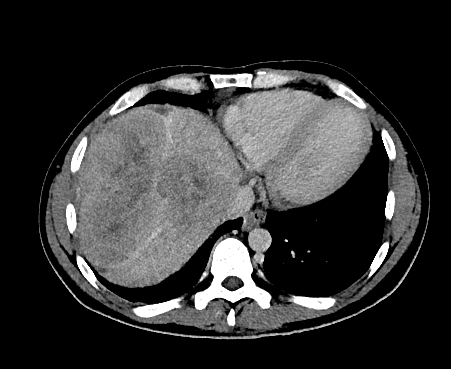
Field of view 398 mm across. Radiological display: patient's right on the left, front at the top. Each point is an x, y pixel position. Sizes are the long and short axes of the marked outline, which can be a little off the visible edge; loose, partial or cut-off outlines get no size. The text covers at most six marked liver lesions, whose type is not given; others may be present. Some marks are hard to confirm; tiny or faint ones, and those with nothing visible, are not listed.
CT abdomen, axial slice, liver window, W 180 L 70.
- Findings: A slightly hypoattenuating mass lesion is seen in the liver; it measures about 151 x 116 mm overall on this slice.
- Appearance: It is hypoattenuating to the liver parenchyma by about 10 HU (70 versus 80 HU). It may consist of adjoining lesions.
- Impression: Slightly hypoattenuating mass lesion in the liver, up to 15.1 cm here.